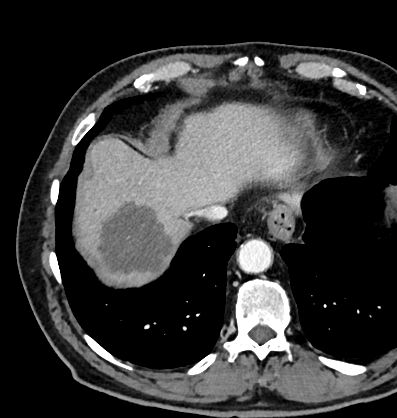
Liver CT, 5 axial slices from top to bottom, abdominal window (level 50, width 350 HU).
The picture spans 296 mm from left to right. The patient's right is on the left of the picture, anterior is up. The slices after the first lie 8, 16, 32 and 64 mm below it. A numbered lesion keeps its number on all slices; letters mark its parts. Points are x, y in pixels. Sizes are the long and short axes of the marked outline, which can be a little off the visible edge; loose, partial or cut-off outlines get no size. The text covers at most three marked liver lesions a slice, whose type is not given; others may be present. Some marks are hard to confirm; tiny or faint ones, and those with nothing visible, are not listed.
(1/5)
(1) There is a round hypoattenuating lesion in the right hepatic lobe, measuring about 57 x 55 mm. It is hypoattenuating to the liver parenchyma by about 65 HU (30 versus 95 HU).
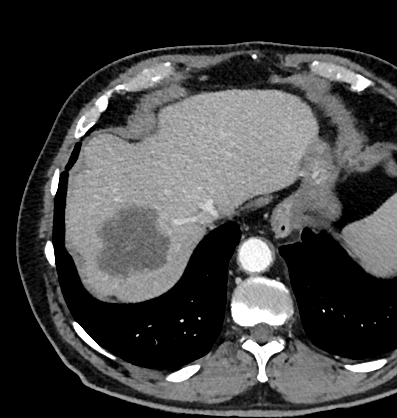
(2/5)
(1) There is a round hypoattenuating mass in the right hepatic lobe, measuring about 61 x 53 mm. It measures about 25 HU against about 90 HU in the liver around it.
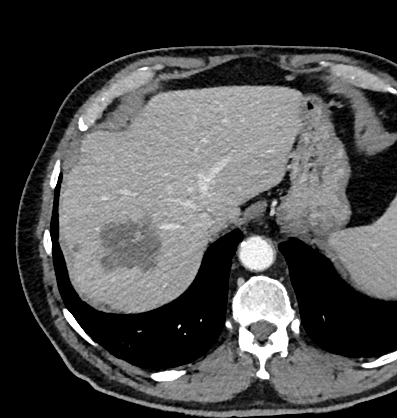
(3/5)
Two focal liver lesions are marked on this slice. (1) Hypoattenuating mass lesion, 52 x 50 mm, in the right lobe, at (130, 244). (2) Hypoattenuating lesion in the right lobe, at (76, 248). It is larger on the slices below. Lesion 1's attenuation is about 35 HU; the adjacent liver is about 95 HU.
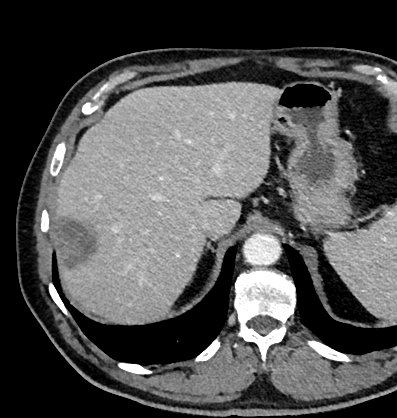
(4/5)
(2) There is a round hypoattenuating lesion in the right liver lobe. It is larger on the slices below. It measures about 35 HU against about 95 HU in the liver around it. It lies at (76, 241).
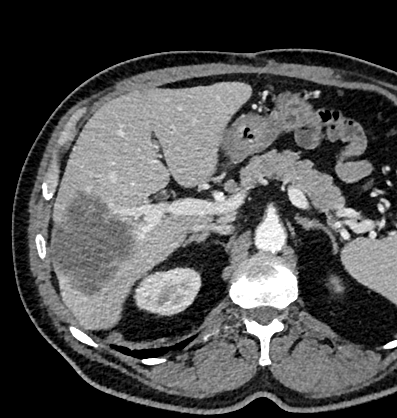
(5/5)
(2) A hypoattenuating mass is seen in the right hepatic lobe; it measures about 78 x 64 mm on this slice. Its attenuation is about 35 HU; the adjacent liver is about 100 HU.
Impression: These slices show two marked liver lesions in the right lobe. The largest spans 66 mm transverse, 78 mm anteroposterior and 85 mm craniocaudal, volume about 140 mL.